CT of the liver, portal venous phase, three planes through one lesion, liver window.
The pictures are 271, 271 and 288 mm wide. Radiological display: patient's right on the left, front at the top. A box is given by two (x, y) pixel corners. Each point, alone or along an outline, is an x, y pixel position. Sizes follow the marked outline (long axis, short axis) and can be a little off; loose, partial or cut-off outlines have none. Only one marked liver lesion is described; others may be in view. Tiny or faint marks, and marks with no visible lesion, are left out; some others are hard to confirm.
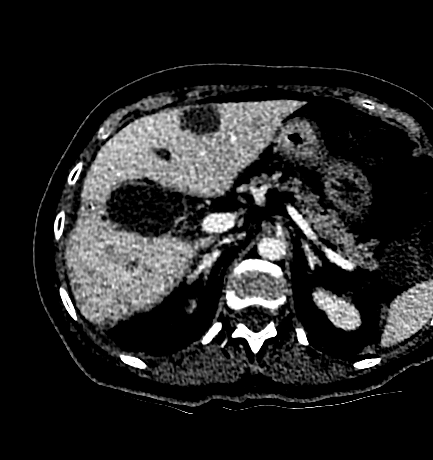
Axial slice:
A hypoattenuating lesion is seen in the liver; it measures about 26 by 21 mm on this slice. It is hypoattenuating to the liver parenchyma by about 95 HU (40 versus 135 HU). It is well defined. Its outline runs through (197, 103) (209, 104) (216, 109) (219, 115) (219, 126) (216, 131) (204, 135) (198, 135) (187, 129) (183, 129) (180, 126) (180, 117) (183, 112).
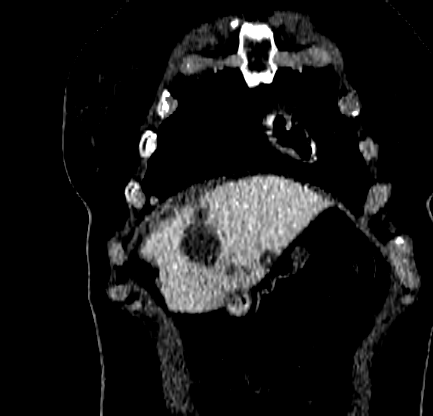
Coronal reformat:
37 by 25 mm. Its outline runs through (198, 208) (203, 208) (206, 211) (205, 223) (209, 227) (213, 227) (219, 243) (219, 255) (214, 265) (196, 265) (196, 262) (190, 261) (180, 249) (184, 230) (190, 224) (195, 223) (194, 211) (197, 211).
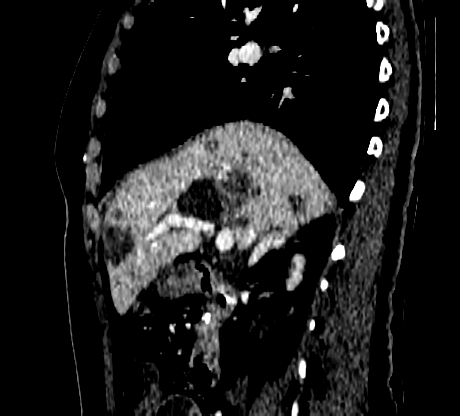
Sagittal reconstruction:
35 by 21 mm overall. Its outline runs through (114, 211) (120, 211) (121, 217) (117, 223) (120, 224) (121, 227) (128, 227) (135, 240) (132, 255) (130, 255) (126, 261) (122, 261) (121, 265) (108, 265) (103, 252) (103, 230) (106, 224) (114, 223).
Summary: The lesion has a longest axial diameter of 26 mm over all slices, spans 38 mm from top to bottom and holds about 7.8 mL.